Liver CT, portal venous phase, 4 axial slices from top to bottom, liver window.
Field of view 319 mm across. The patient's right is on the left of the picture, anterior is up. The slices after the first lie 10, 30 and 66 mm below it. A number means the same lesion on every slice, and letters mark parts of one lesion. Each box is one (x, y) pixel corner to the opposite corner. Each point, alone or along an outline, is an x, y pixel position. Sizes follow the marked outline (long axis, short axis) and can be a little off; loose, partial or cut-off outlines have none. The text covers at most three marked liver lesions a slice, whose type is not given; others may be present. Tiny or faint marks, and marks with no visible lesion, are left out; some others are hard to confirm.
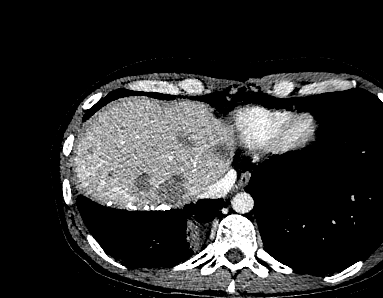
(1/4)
Six focal liver lesions are marked on this slice. (1) 3.0 x 2.3 cm hypoattenuating mass lesion mainly in the right lobe, within (156, 174) to (186, 205). (2) Round poorly enhancing, hypoattenuating focal lesion in the right liver lobe, posteriorly, at (142, 183). It is larger on the slices below. (3) 1.6 x 1.3 cm rounded hypoattenuating, poorly enhancing lesion in the liver, within (212, 143) to (230, 159). Lesion 1's attenuation is about 60 HU; the adjacent liver is about 90 HU.
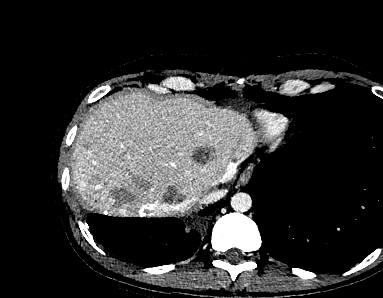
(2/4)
Three marked liver lesions are seen on this slice. (2) Lobulated hypoattenuating lesion in the right hepatic lobe, posteriorly, at (130, 198). (3) 2.2 x 1.6 cm oval poorly enhancing, hypoattenuating lesion in the liver, within (192, 146) to (217, 164). (1) 1.9 x 1.6 cm poorly enhancing, hypoattenuating lesion in the right hepatic lobe, toward the back, within (162, 185) to (184, 203). Lesion 2 is hypoattenuating to the liver parenchyma by about 20 HU (70 versus 90 HU). It could be a cluster of lesions or two adjacent lesions that have merged.
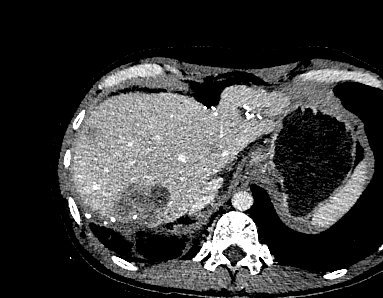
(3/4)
At least two marked liver lesions are seen on this slice. (2) 4.7 x 3.4 cm oval poorly enhancing, hypoattenuating lesion in the right hepatic lobe, toward the back, within (115, 184) to (169, 223). (4) Hypoattenuating lesion, 1.0 x 0.9 cm, in the right liver lobe, within (87, 127) to (96, 137). Lesion 2 measures about 60 HU against about 90 HU in the liver around it.
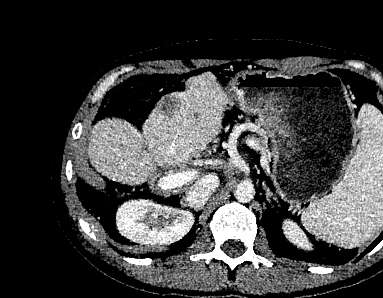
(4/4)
Two focal liver lesions are marked on this slice. (5) 2.0 x 1.7 cm hypoattenuating lesion in the liver, abutting the liver capsule, within (159, 96) to (179, 118). (6) Hypoattenuating lesion, 0.7 cm, in the liver, within (192, 111) to (199, 117). Lesion 5's attenuation is about 60 HU; the adjacent liver is about 100 HU.
Impression: The scan holds more than 15 marked liver lesions.